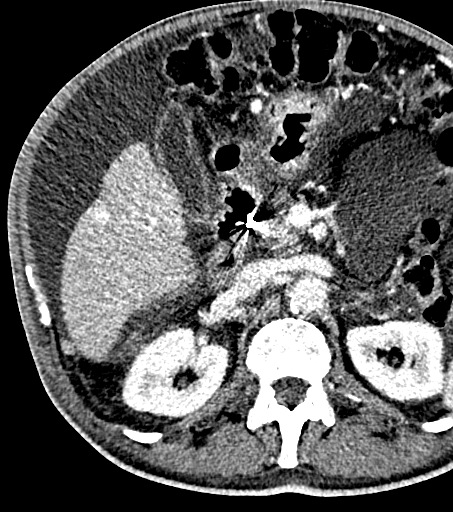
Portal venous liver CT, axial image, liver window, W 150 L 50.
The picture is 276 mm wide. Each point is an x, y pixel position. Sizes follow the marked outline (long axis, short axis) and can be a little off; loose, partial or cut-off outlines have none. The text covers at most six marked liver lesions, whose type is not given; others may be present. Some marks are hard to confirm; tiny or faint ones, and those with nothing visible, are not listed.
On this image: Rounded hyperattenuating lesion in the right lobe, about 10 by 8 mm. It is hyperattenuating to the liver parenchyma by about 50 HU (130 versus 80 HU). Location on the image: (100, 214).
IMPRESSION: Rounded hyperattenuating lesion in the right lobe, 1.0 cm on this slice.